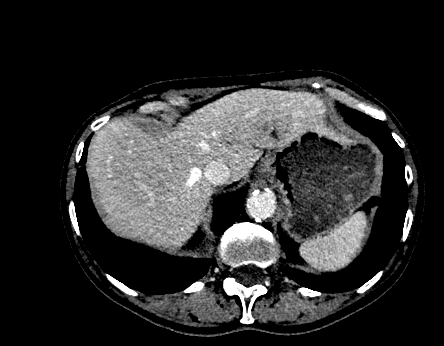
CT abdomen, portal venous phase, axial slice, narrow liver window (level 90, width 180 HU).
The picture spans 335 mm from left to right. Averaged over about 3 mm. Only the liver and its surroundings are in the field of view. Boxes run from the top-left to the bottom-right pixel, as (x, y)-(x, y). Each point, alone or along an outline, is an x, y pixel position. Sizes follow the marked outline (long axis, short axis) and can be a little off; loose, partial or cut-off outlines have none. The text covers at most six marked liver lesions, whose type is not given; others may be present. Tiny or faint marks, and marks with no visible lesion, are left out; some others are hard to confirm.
{"findings": "A lesion is seen in the left liver lobe.", "position": "It lies at (278, 129).", "impression": "Lesion in the left liver lobe on this slice."}